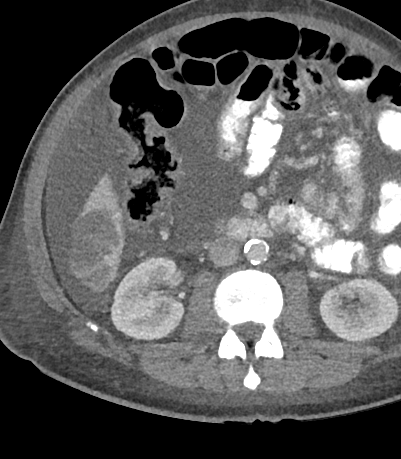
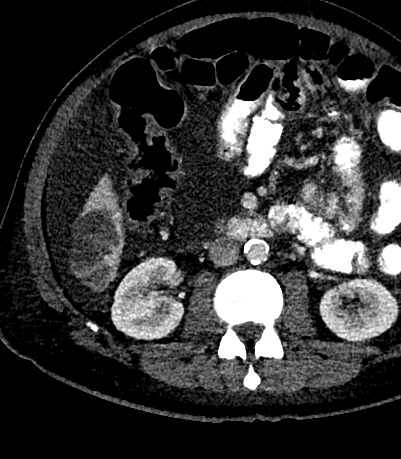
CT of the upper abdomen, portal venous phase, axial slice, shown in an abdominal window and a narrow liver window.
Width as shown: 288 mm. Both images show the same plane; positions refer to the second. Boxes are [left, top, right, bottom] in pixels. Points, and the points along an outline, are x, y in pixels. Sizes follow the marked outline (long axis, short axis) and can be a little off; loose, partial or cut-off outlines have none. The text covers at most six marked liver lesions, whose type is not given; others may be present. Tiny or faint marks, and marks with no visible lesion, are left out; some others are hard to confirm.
Description: Mass lesion in the right hepatic lobe. It lies at (93, 236).
Summary: Mass lesion in the right hepatic lobe on this slice.